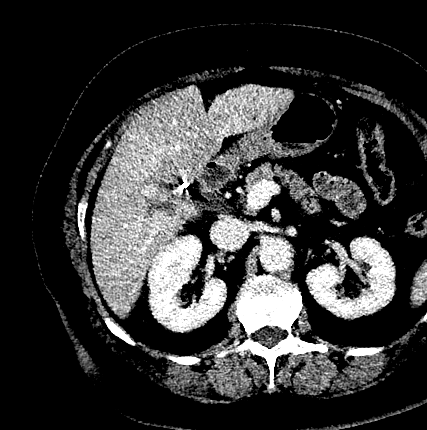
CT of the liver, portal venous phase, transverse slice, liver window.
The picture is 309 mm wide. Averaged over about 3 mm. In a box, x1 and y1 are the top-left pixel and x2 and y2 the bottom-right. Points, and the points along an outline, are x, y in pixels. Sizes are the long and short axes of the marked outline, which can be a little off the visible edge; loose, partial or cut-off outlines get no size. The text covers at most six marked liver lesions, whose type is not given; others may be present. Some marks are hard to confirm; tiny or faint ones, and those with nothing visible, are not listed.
Findings: This slice shows a poorly enhancing, hypoattenuating lesion in the right liver lobe. It is hypoattenuating to the liver parenchyma by about 40 HU (40 versus 80 HU). Position: (164, 204).
Summary: Poorly enhancing, hypoattenuating lesion in the right liver lobe.